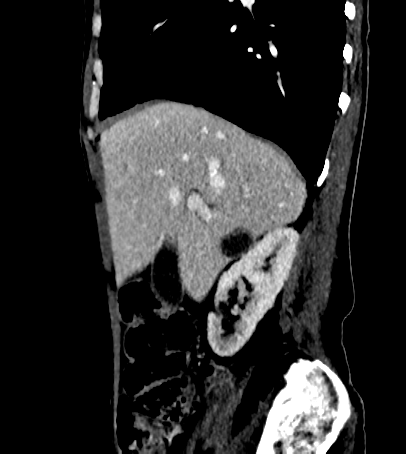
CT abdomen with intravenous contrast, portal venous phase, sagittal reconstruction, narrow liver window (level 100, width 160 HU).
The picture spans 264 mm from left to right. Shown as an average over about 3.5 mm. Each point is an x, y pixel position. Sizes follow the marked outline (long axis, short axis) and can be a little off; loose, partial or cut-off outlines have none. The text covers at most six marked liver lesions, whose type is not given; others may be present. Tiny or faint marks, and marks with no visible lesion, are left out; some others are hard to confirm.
Description: Oval hypoattenuating lesion in the right liver lobe, about 24 by 17 mm. Its attenuation is about 25 HU; the adjacent liver is about 110 HU. It is well circumscribed.
Conclusion: Oval hypoattenuating lesion in the right liver lobe, 2.4 cm on this plane.